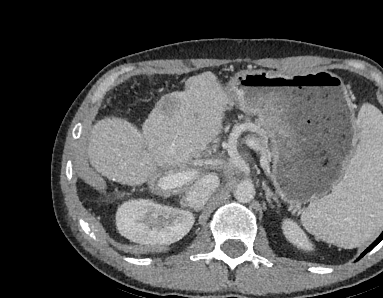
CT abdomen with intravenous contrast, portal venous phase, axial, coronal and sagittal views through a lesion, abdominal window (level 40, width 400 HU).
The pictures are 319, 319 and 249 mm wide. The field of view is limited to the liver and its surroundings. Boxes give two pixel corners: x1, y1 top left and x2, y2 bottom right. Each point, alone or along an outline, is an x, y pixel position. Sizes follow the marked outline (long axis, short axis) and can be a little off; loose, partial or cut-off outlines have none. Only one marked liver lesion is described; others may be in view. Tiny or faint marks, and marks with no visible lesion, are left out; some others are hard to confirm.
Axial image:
A rounded hypoattenuating lesion is seen in the liver, subcapsular; it measures about 2.0 x 1.7 cm on this slice. It is hypoattenuating to the liver parenchyma by about 40 HU (60 versus 100 HU). Its outline runs through 166,96 174,96 179,101 178,110 175,115 171,118 166,117 159,109 160,101.
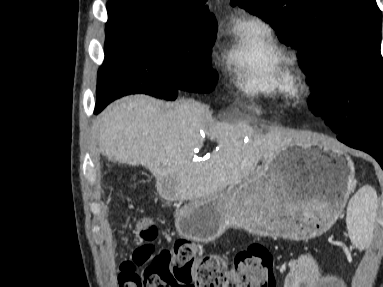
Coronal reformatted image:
1.9 x 1.8 cm. Outline: 165,175 174,175 179,182 178,190 172,196 166,196 160,190 159,181 161,177.
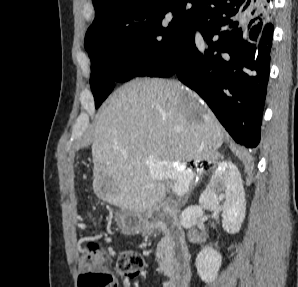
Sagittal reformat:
2.2 x 1.8 cm. Its edge follows 99,174 111,176 117,182 118,192 115,194 109,194 108,196 103,196 102,194 99,193 96,188 96,180.
Summary: The lesion is 1.8 x 2.0 x 2.0 cm in extent (transverse x anteroposterior x craniocaudal), about 3.3 mL.